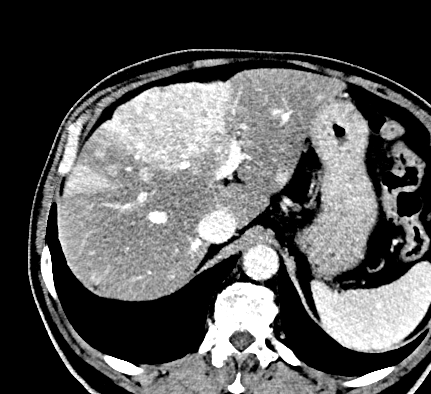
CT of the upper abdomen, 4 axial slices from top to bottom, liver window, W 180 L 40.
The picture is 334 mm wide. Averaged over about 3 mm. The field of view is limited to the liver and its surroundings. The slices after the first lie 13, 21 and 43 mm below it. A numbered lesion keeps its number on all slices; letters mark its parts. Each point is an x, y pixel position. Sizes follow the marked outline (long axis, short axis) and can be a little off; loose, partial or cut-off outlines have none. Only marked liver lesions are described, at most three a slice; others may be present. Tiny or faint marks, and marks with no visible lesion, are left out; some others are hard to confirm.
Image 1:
At least two marked liver lesions are seen on this slice. (1) Mass in the liver, at (163, 131). (2) 12 x 8 mm oval hyperattenuating focal lesion in the left hepatic lobe, subcapsular, at (282, 178).
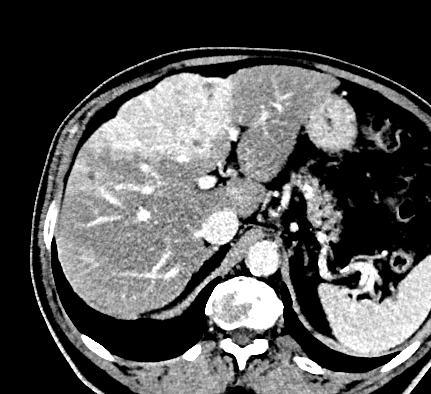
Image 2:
At least two marked liver lesions are seen on this slice. (1) Lobulated mass, in the liver, at (146, 132). (3) 7 x 5 mm lesion in the left liver lobe, at (197, 143). At this size, lesion 3 is too small to characterize. Lesion 1 could be a cluster of lesions or two adjacent lesions that have merged.
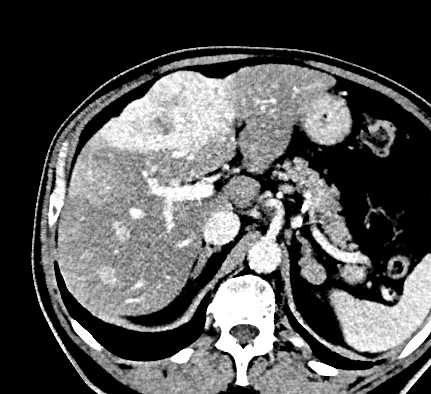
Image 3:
At least three marked liver lesions are seen on this slice. (1) Large lesion, mainly in the left lobe, abutting the liver capsule, at (180, 100). (4) Hyperattenuating lesion, 12 x 10 mm, in the right hepatic lobe, posteriorly, at (106, 274). (5) Hyperattenuating lesion in the right liver lobe, at (121, 232).
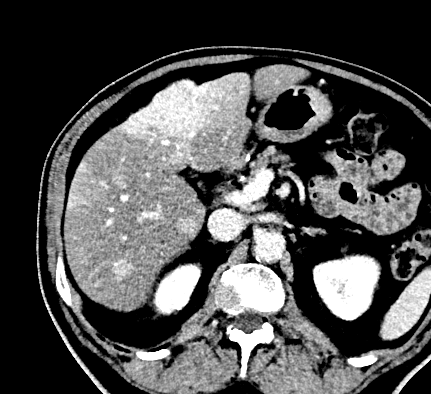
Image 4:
This slice shows three marked liver lesions. (1) Large hyperattenuating lesion, in the liver, abutting the liver capsule, at (179, 105). (6) Hyperattenuating lesion, in the right hepatic lobe, posteriorly, at (122, 268). (7) Hyperattenuating lesion, in the right lobe, at (187, 227). Lesion 1 may consist of adjoining lesions.
IMPRESSION: Seven marked liver lesions are seen on these slices in both lobes.